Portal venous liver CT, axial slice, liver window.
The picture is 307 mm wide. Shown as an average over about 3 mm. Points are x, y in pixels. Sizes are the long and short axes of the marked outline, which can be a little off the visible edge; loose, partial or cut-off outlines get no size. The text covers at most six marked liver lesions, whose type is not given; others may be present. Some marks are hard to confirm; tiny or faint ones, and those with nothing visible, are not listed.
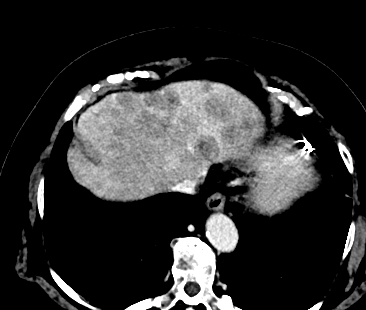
On this image: This slice shows at least four marked areas, which belong to at least two liver lesions. (1a) Large lobulated mildly hypoattenuating part, mostly in the left hepatic lobe, at (149, 115). This slice passes near its upper end. (1b) Hypoattenuating part in the left liver lobe, at (215, 107). This slice passes near its upper end. (2) Rounded hypoattenuating focal lesion, 2.3 x 2.2 cm, in the left lobe, at (206, 148). (1c) Hypoattenuating part, in the left liver lobe, at (207, 86). This slice passes near its upper end. Part 1a's attenuation is about 80 HU; the adjacent liver is about 95 HU. Its outline is notched, as when neighboring lesions touch.
Conclusion: Multiple liver lesions in the left lobe. All are hypoattenuating to the liver.